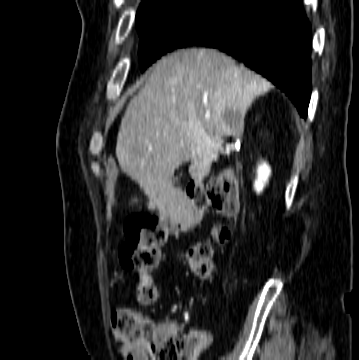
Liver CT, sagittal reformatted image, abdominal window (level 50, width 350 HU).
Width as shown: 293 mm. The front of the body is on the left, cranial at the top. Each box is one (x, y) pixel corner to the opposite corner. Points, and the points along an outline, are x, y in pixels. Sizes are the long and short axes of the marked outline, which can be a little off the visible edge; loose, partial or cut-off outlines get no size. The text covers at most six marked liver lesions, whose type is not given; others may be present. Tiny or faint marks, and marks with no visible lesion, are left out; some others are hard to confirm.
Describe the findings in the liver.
A hypoattenuating focal lesion is seen in the right lobe; it measures about 16 x 12 mm on this plane.
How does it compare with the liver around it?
It is hypoattenuating to the liver parenchyma by about 55 HU (45 versus 100 HU). It is well defined.
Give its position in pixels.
Location on the image: (224, 107) to (238, 124).